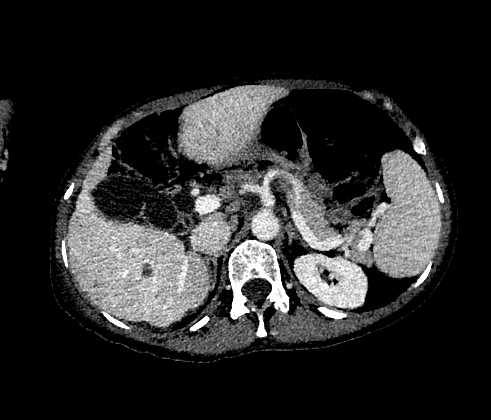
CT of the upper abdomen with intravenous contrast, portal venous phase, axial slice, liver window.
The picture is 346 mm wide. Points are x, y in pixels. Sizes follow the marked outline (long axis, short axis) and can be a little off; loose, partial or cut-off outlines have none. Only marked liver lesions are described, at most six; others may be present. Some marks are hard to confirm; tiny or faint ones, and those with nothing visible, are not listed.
There is a hypoattenuating focal lesion in the right hepatic lobe, posteriorly. It is larger on the slices below. Position: (146, 270).